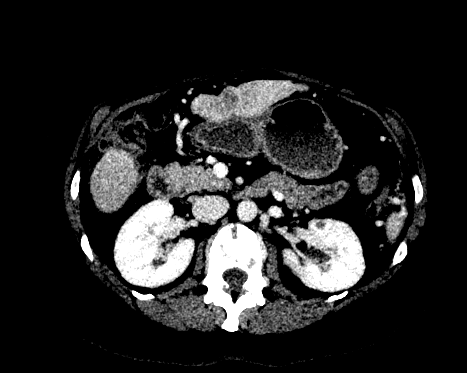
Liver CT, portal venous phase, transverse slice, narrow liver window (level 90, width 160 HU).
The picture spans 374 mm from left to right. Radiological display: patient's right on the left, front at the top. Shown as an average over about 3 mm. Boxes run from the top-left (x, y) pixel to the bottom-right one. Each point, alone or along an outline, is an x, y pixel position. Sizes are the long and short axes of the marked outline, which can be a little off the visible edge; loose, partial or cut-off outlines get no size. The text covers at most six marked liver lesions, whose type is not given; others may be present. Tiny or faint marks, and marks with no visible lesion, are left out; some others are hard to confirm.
There is a rounded hypoattenuating focal lesion in the left hepatic lobe, measuring about 11 by 10 mm. It is hypoattenuating to the liver parenchyma by about 30 HU (75 versus 105 HU). Its edge follows 226,93 234,94 236,96 236,101 232,104 226,103 224,98.